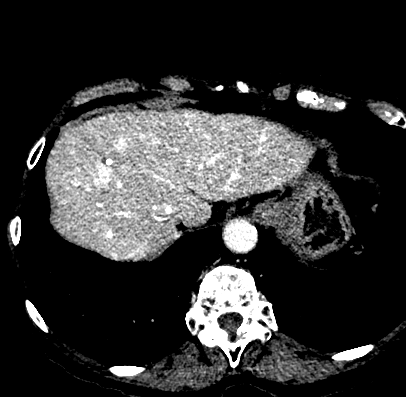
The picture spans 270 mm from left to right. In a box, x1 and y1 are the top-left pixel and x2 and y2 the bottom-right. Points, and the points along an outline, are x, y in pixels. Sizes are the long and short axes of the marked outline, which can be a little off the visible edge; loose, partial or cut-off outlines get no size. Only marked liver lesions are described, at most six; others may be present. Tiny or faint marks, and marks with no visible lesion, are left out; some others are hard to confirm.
CT of the upper abdomen with intravenous contrast, portal venous phase, axial slice, liver window, W 150 L 90.
{"findings": "Hyperattenuating lesion in the right liver lobe, about 14 by 10 mm.", "appearance": "Its attenuation is about 160 HU; the adjacent liver is about 115 HU.", "position": "x1=95 y1=164 x2=110 y2=185.", "impression": "Hyperattenuating lesion in the right liver lobe, 1.4 cm on this slice."}